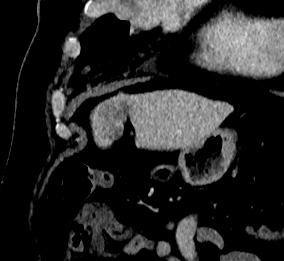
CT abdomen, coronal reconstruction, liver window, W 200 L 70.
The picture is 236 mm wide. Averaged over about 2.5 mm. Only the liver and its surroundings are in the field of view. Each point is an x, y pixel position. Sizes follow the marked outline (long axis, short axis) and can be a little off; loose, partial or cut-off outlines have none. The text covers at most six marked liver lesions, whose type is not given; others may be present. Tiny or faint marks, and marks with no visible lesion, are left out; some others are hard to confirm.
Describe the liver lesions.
A hypoattenuating mass lesion is seen mostly in the right hepatic lobe, subcapsular.
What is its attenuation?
It is hypoattenuating to the liver parenchyma by about 20 HU (55 versus 75 HU). It may consist of adjoining lesions.
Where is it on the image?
Location on the image: (114, 115).